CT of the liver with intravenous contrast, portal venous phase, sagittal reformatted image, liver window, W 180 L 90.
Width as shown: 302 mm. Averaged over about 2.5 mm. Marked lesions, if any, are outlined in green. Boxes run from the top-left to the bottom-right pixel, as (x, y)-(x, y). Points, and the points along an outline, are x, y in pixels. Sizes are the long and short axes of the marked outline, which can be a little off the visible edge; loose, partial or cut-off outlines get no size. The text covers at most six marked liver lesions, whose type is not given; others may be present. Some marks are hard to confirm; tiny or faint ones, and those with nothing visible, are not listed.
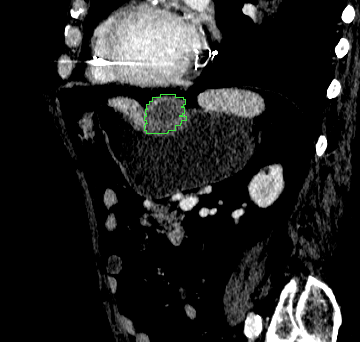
On this image: A mass is seen in the left hepatic lobe; it measures about 41 x 30 mm on this plane.
Summary: Mass, 4.1 cm, in the left hepatic lobe.